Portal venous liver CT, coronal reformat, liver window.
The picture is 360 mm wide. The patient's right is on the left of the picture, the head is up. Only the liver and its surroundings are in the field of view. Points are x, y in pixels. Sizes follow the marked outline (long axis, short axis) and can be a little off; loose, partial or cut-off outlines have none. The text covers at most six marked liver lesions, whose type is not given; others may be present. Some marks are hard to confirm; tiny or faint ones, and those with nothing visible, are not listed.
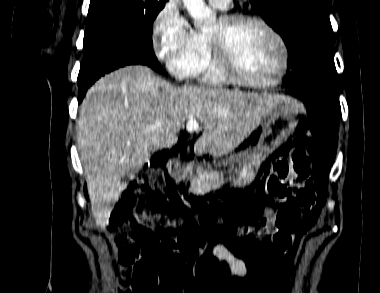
This plane shows a hypoattenuating, poorly enhancing focal lesion in the right liver lobe. It measures about 60 HU against about 100 HU in the liver around it. It lies at (126, 178).